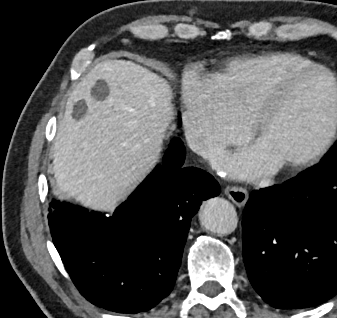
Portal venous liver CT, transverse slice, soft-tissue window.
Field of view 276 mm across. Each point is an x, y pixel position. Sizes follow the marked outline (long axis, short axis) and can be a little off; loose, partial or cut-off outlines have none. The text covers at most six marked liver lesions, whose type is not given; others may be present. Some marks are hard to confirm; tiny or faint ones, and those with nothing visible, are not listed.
- Findings: Two marked liver lesions are seen on this slice. (1) Rounded hypoattenuating lesion, 17 x 15 mm, in the liver, at (99, 91). (2) Hypoattenuating focal lesion, 17 x 13 mm, in the right lobe, at (80, 109).
- Appearance: Lesion 1 is hypoattenuating to the liver parenchyma by about 110 HU (15 versus 125 HU). It is well circumscribed.
- Impression: Two liver lesions, the largest 1.7 cm on this slice.